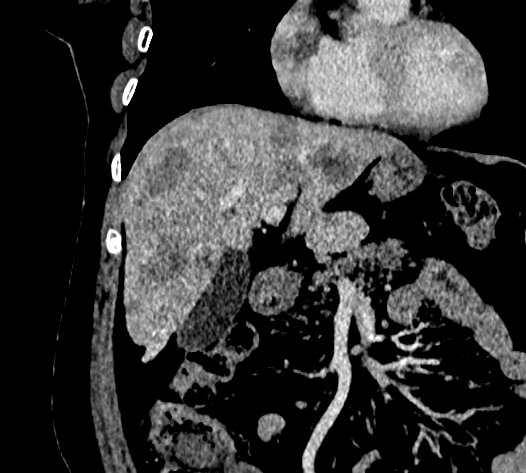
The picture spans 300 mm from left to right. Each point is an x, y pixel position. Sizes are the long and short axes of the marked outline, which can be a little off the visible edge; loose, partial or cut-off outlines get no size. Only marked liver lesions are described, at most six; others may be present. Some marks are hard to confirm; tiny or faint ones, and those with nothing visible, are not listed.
Portal venous abdominal CT, coronal reformat, liver window.
Four focal liver lesions are marked on this plane. (1) Hypoattenuating lesion in the right hepatic lobe, at (172, 260). (2) Lobulated faintly hypoattenuating lesion, in the liver, at (284, 135). (3) Ovoid hypoattenuating focal lesion, 2.9 x 2.2 cm, in the left hepatic lobe, at (336, 165). (4) Oval hypoattenuating lesion, 3.2 x 1.9 cm, in the right lobe, at (167, 174). Lesion 1's attenuation is about 60 HU; the adjacent liver is about 80 HU. It may consist of adjoining lesions.